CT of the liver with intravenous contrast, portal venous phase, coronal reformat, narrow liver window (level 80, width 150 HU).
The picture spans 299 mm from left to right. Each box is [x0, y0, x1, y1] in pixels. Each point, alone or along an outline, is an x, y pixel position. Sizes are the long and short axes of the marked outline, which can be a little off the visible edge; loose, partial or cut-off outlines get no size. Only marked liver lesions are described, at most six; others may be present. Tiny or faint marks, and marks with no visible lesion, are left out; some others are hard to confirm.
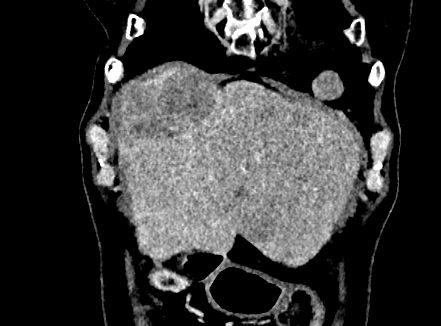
This plane shows at least five marked areas, which belong to at least four liver lesions. (1a) Large slightly hypoattenuating part mainly in the left lobe, at (152, 116). This plane passes near its edge. (2) 2.2 x 2.1 cm faintly hypoattenuating focal lesion in the left liver lobe, within [244, 211, 273, 240]. (1b) Faintly hypoattenuating part in the liver, at (122, 163). This plane passes near its edge. (3) 1.1 x 0.7 cm ovoid hypoattenuating focal lesion in the left liver lobe, within [260, 106, 273, 117]. (4) 0.9 cm hypoattenuating focal lesion in the left lobe, within [236, 186, 247, 198]. Part 1a measures about 80 HU against about 95 HU in the liver around it. It may consist of adjoining lesions.